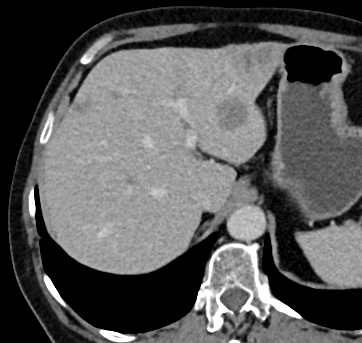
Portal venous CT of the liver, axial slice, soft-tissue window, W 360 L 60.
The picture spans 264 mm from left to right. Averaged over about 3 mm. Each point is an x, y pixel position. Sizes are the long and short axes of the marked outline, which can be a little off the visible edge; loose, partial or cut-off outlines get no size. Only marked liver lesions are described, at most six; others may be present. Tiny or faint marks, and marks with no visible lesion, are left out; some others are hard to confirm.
{"findings": "Four focal liver lesions are marked on this slice. (1) Ovoid hypoattenuating lesion, 3.3 x 2.0 cm, in the left lobe, abutting the liver capsule, at (248, 59). (2) 2.6 x 2.3 cm hypoattenuating lesion in the left hepatic lobe, at (232, 113). (3) Hypoattenuating focal lesion, 1.4 x 1.0 cm, in the right hepatic lobe, anteriorly, at (82, 106). (4) Hypoattenuating focal lesion, 0.6 x 0.4 cm, in the liver, at (115, 95). Lesion 4 is too small to characterize.", "appearance": "Lesion 1 measures about 70 HU against about 95 HU in the liver around it.", "impression": "Four liver lesions in both lobes, the largest 3.3 cm on this slice. All are hypoattenuating to the liver."}